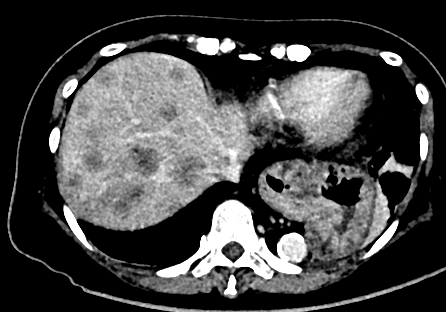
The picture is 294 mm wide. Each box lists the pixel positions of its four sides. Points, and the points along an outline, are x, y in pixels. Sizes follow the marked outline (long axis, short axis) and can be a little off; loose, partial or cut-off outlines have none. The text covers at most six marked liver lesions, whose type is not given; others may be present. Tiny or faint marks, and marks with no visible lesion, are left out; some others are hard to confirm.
Portal venous liver CT, axial image, narrow liver window (level 70, width 180 HU).
- Findings: This slice shows at least nine marked liver lesions. (1) Hypoattenuating lesion, in the right hepatic lobe, at (123, 201). It is larger on the slices below. (2) 2.2 x 2.2 cm round hypoattenuating lesion in the liver, within left=172, top=154, right=203, bottom=186. (3) Poorly enhancing, hypoattenuating lesion, 2.2 x 1.9 cm, in the right lobe, within left=130, top=146, right=159, bottom=175. (4) 1.2 x 1.2 cm round hypoattenuating, poorly enhancing focal lesion in the right hepatic lobe, within left=85, top=152, right=101, bottom=169. (5) Rounded hypoattenuating, poorly enhancing lesion, 1.1 x 1.0 cm, in the right hepatic lobe, within left=66, top=173, right=81, bottom=189. (6) Hypoattenuating focal lesion, 1.1 x 1.0 cm, in the liver, within left=161, top=106, right=176, bottom=119.
- Appearance: Lesion 1's attenuation is about 65 HU; the adjacent liver is about 90 HU.
- Impression: Multiple liver lesions. All are hypoattenuating to the liver.